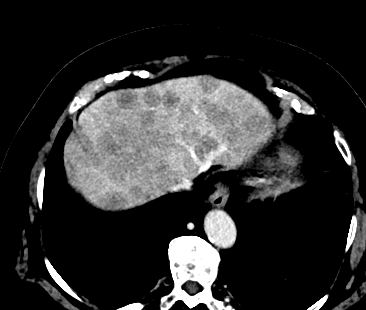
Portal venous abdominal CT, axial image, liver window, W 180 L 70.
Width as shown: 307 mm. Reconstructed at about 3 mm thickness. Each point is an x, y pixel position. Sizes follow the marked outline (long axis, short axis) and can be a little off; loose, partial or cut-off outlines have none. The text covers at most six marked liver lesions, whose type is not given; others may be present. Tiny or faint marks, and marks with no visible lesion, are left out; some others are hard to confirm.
This slice shows at least six marked areas, which belong to at least three liver lesions. (1a) Large slightly hypoattenuating part mostly in the left hepatic lobe, at (149, 110). (1b) Large slightly hypoattenuating part in the left liver lobe, at (252, 127). (2) Hypoattenuating focal lesion, 24 x 19 mm, in the left lobe, at (205, 145). (1c) 22 x 16 mm hypoattenuating part in the right lobe, subcapsular, at (114, 202). (3) Mildly hypoattenuating focal lesion in the liver, at (108, 145). (1d) 17 x 13 mm hypoattenuating part in the left lobe, abutting the liver capsule, at (208, 85). Part 1a's attenuation is about 85 HU; the adjacent liver is about 100 HU. Its outline is notched, as when neighboring lesions touch.